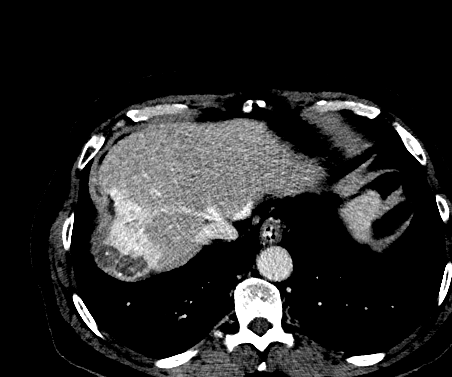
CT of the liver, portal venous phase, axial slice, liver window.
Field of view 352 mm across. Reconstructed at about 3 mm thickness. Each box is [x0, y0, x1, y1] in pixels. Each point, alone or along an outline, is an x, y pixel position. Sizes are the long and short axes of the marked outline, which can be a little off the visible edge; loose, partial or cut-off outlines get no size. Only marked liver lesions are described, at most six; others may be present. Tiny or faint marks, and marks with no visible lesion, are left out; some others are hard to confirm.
There is a hypoattenuating lesion in the right lobe, toward the back, subcapsular, measuring about 42 by 19 mm. Its attenuation is about 60 HU; the adjacent liver is about 100 HU. Its edge follows 101,245 113,246 123,254 141,256 146,262 146,267 142,271 130,277 123,276 112,268 102,267 96,262 94,258 95,250.